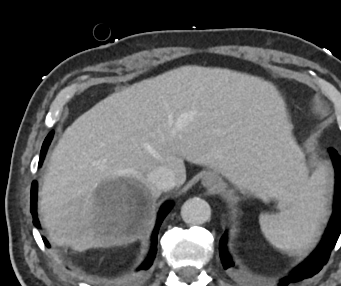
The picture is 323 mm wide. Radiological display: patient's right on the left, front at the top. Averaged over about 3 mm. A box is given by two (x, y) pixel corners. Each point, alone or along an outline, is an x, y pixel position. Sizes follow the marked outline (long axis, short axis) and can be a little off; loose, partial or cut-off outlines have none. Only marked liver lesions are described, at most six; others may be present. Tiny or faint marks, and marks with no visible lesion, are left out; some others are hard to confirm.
CT abdomen, portal venous phase, axial image, soft-tissue window.
Description: Rounded hypoattenuating lesion mainly in the right lobe, abutting the liver capsule, about 70 x 65 mm. It is hypoattenuating to the liver parenchyma by about 60 HU (25 versus 85 HU). Its outline runs through (114, 177) (133, 177) (141, 181) (151, 192) (154, 202) (154, 209) (150, 223) (150, 228) (144, 236) (137, 237) (123, 242) (114, 242) (110, 244) (105, 244) (101, 242) (93, 234) (93, 225) (90, 218) (91, 195) (94, 189) (102, 180).
Conclusion: Rounded hypoattenuating lesion mainly in the right lobe, 7.0 cm on this slice.